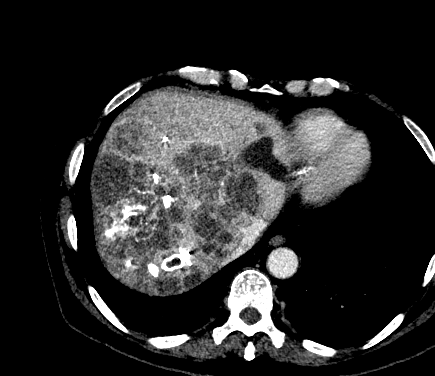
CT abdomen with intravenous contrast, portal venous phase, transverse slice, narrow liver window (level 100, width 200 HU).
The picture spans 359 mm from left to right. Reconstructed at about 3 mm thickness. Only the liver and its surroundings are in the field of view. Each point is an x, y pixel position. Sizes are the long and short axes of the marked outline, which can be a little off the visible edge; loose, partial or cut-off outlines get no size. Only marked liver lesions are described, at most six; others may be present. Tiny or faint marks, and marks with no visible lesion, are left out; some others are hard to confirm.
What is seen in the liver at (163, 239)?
Large heterogeneous mass in the liver. Its attenuation is heterogeneous, from about 40 to 180 HU. It contains markedly hyperattenuating material (over 1000 HU).
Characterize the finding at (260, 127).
Round hypoattenuating lesion in the left hepatic lobe, about 10 by 9 mm. It is hypoattenuating to the liver parenchyma by about 50 HU (70 versus 120 HU).